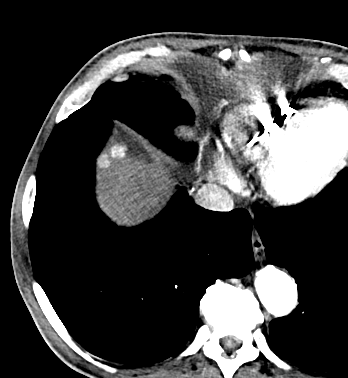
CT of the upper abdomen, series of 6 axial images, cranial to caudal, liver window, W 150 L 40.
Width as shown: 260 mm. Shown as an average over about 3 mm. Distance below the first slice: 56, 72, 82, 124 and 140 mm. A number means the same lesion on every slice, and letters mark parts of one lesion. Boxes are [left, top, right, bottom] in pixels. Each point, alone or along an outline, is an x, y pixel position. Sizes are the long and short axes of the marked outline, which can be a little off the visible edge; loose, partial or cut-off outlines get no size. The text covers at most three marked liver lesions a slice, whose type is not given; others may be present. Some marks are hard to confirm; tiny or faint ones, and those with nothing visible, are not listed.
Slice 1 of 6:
This slice shows two marked areas that join into one lesion outside it. (1a) Round hyperattenuating part in the right liver lobe, at (104, 161). This slice passes near its upper end. (1b) Rounded hyperattenuating part, in the liver, at (118, 152). This slice passes near its upper end. Part 1a measures about 70 HU against about 40 HU in the liver around it.
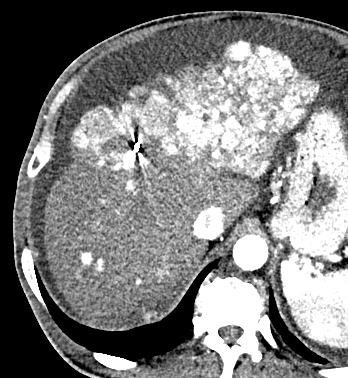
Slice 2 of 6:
Five marked liver lesions are seen on this slice. (1) Lobulated hyperattenuating mass lesion, 195 x 100 mm overall, in the liver, within [70, 39, 319, 191]. (2) Hyperattenuating focal lesion, 12 x 10 mm, in the right liver lobe, toward the back, within [159, 266, 171, 280]. (3) Rounded hyperattenuating lesion, 11 x 9 mm, in the right liver lobe, posteriorly, within [80, 252, 91, 265]. Lesion 1 measures about 80 HU against about 30 HU in the liver around it. It is heterogeneous.
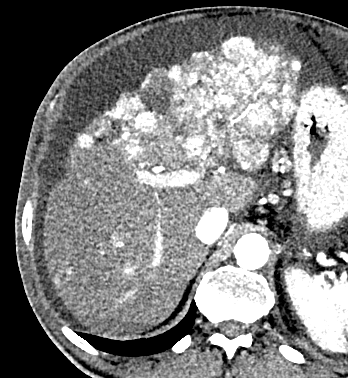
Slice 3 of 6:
(1) Large hyperattenuating mass lesion in the liver. Its attenuation is about 75 HU; the adjacent liver is about 25 HU. Its attenuation is heterogeneous. It lies at (228, 102).
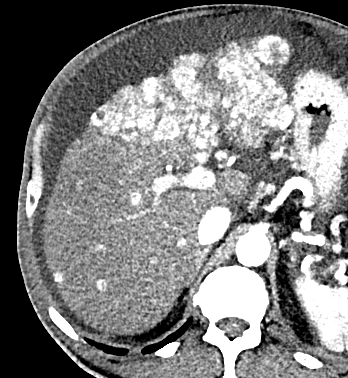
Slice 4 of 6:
Five focal liver lesions are marked on this slice. (1) Large hyperattenuating mass in the liver, at (242, 94). (4) 10 x 9 mm round hyperattenuating lesion in the right hepatic lobe, toward the back, within [52, 272, 63, 283]. (5) 10 x 9 mm round hyperattenuating lesion in the right lobe, within [129, 193, 140, 204]. Lesion 1's attenuation is about 80 HU; the adjacent liver is about 30 HU. Its attenuation is heterogeneous.
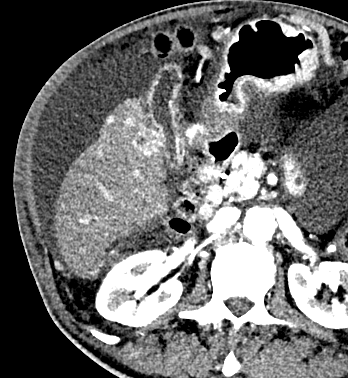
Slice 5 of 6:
This slice shows two marked liver lesions. (1) Hyperattenuating mass lesion in the liver, at (147, 138). This slice passes near its lower end. (6) Rounded hyperattenuating lesion, 10 x 9 mm, in the right lobe, toward the front, within [106, 115, 117, 126]. Lesion 1 is hyperattenuating to the liver parenchyma by about 20 HU (70 versus 50 HU). Its attenuation is heterogeneous, from about 40 to 105 HU.
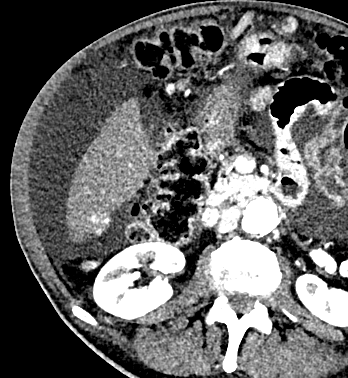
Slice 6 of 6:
(7) A hyperattenuating focal lesion is seen in the right liver lobe. Its attenuation is about 65 HU; the adjacent liver is about 45 HU. It lies at (100, 224).
Conclusion: The scan holds more than 15 marked liver lesions in both lobes.